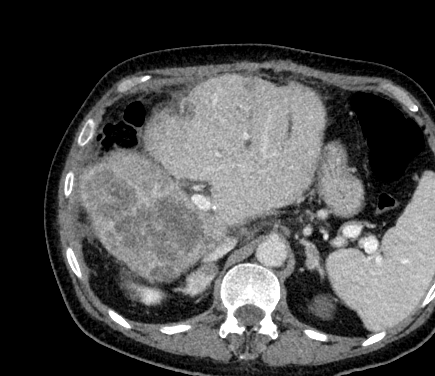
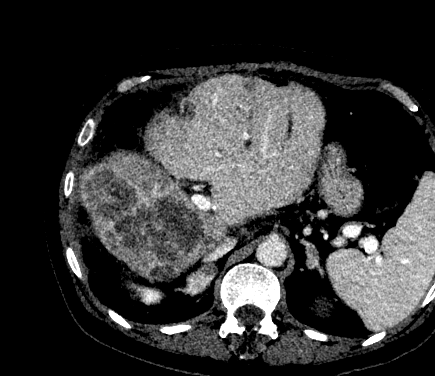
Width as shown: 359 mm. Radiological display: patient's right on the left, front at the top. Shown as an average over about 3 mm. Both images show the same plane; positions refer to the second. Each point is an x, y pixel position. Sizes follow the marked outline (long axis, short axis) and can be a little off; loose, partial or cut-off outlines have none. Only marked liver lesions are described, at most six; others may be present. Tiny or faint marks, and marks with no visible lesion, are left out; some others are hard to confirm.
CT of the liver, portal venous phase, transverse slice, shown in an abdominal window and a narrow liver window.
{"findings": "This slice shows three marked liver lesions. (1) Lobulated hypoattenuating lesion, 116 x 68 mm overall, mostly in the right hepatic lobe, at (165, 236). (2) Hypoattenuating, poorly enhancing lesion, in the left hepatic lobe, at (186, 112). (3) 12 x 11 mm round hypoattenuating lesion in the left lobe, at (250, 85).", "appearance": "Lesion 1 is hypoattenuating to the liver parenchyma by about 35 HU (65 versus 100 HU). It shows heterogeneous contrast enhancement, from about 40 to 100 HU. It may consist of adjoining lesions.", "impression": "Multiple liver lesions in both lobes, up to 11.6 cm here. All are hypoattenuating to the liver."}